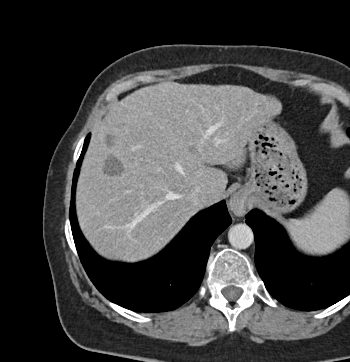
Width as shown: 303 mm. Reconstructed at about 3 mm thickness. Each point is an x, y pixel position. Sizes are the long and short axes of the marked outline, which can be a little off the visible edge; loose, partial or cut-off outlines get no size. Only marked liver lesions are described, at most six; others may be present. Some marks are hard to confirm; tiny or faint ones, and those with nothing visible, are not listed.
CT abdomen, portal venous phase, axial image, soft-tissue window.
Description: This slice shows two marked liver lesions. (1) Rounded hypoattenuating focal lesion, 19 x 17 mm, in the right hepatic lobe, at (112, 166). (2) Hypoattenuating focal lesion, 11 x 9 mm, in the right hepatic lobe, at (109, 139). Lesion 1 is hypoattenuating to the liver parenchyma by about 55 HU (30 versus 85 HU). Its margin is well defined.
IMPRESSION: Multiple liver lesions in the right lobe, up to 1.9 cm here.